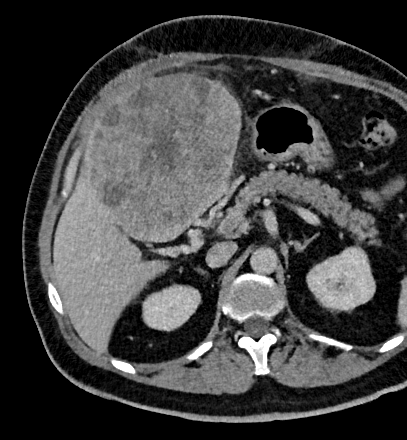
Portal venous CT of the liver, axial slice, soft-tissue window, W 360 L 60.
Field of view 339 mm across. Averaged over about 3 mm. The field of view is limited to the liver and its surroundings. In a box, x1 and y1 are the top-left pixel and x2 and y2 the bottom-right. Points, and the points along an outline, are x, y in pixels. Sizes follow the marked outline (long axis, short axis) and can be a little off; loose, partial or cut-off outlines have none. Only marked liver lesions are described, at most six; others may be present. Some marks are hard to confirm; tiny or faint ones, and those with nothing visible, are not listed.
Description: Hypoattenuating lesion in the liver, subcapsular, about 14.5 x 11.5 cm. Its attenuation is about 60 HU; the adjacent liver is about 90 HU. It is partially enhancing, ranging from about 20 to 85 HU. Its outline runs through 173,75 209,78 231,94 239,114 238,143 224,179 204,204 162,232 134,234 116,207 100,201 91,181 98,139 95,135 105,127 101,119 108,107 120,108 140,87 149,88.
Conclusion: Hypoattenuating lesion, 14.5 cm, in the liver.